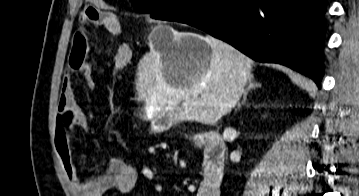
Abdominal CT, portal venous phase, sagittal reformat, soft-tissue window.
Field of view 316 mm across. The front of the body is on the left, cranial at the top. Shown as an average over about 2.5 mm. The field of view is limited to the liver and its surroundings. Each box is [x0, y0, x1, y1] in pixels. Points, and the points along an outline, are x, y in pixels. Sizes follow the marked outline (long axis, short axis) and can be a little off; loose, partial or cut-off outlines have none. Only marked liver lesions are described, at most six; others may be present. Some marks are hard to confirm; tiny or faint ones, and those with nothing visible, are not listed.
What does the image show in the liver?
Hypoattenuating lesion in the liver, about 65 x 49 mm.
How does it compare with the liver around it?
It measures about 40 HU against about 125 HU in the liver around it. It is partially enhancing, ranging from about 15 to 85 HU. It is well defined.
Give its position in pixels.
Its bounding box is [152, 27, 211, 91].